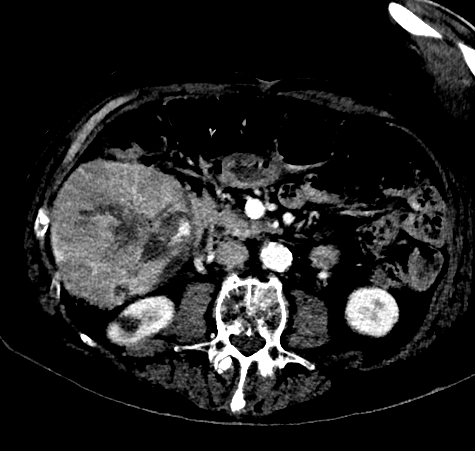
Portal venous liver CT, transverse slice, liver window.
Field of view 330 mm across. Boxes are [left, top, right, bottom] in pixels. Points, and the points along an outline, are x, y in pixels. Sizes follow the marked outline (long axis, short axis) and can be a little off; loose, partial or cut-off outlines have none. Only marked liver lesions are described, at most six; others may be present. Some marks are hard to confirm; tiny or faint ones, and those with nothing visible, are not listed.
There is a large mass lesion mainly in the right lobe, abutting the liver capsule. It enhances unevenly, from about 40 to 100 HU. It lies at (115, 225).